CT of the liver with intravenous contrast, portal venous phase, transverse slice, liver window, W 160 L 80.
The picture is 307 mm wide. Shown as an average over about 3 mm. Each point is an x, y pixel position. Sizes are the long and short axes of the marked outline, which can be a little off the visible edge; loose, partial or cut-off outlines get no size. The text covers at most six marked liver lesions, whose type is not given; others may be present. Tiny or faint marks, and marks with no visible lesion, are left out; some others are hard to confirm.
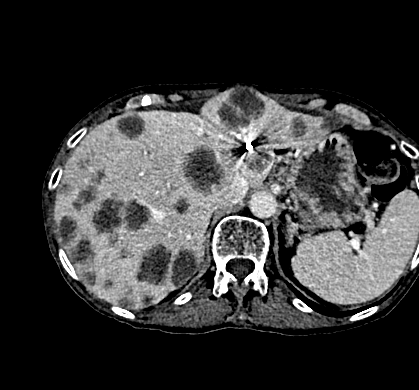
This slice shows 16 marked areas, which belong to nine liver lesions. (1a) 48 x 28 mm hypoattenuating, poorly enhancing part mostly in the right hepatic lobe, at (158, 264). (1b) Hypoattenuating part, 44 x 34 mm, in the right liver lobe, at (111, 214). (2) 34 x 28 mm poorly enhancing, hypoattenuating mass in the liver, at (201, 168). (3) Poorly enhancing, hypoattenuating lesion, 35 x 28 mm, in the left hepatic lobe, at (240, 108). (1c) Hypoattenuating part, 38 x 18 mm, in the right liver lobe, at (81, 252). (1d) Lobulated hypoattenuating, poorly enhancing part in the right lobe, 33 x 12 mm overall, at (87, 195). Part 1a measures about 40 HU against about 100 HU in the liver around it.